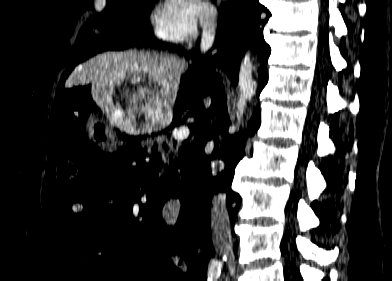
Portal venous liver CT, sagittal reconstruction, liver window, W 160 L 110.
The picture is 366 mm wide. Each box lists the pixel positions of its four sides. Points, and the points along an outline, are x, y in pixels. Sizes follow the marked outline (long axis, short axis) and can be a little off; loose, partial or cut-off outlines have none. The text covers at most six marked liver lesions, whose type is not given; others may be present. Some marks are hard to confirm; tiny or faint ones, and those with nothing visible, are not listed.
Hypoattenuating mass in the left lobe, about 62 by 49 mm. It measures about 95 HU against about 120 HU in the liver around it. It shows heterogeneous contrast enhancement, from about 50 to 135 HU. Its edge follows (141, 69) (147, 71) (155, 81) (160, 81) (172, 96) (168, 119) (161, 128) (156, 128) (155, 130) (154, 128) (153, 130) (152, 128) (148, 130) (147, 128) (146, 130) (133, 130) (121, 111) (115, 108) (112, 100) (114, 86) (124, 73) (126, 71) (140, 71).